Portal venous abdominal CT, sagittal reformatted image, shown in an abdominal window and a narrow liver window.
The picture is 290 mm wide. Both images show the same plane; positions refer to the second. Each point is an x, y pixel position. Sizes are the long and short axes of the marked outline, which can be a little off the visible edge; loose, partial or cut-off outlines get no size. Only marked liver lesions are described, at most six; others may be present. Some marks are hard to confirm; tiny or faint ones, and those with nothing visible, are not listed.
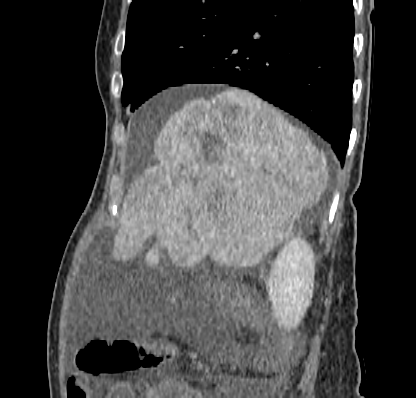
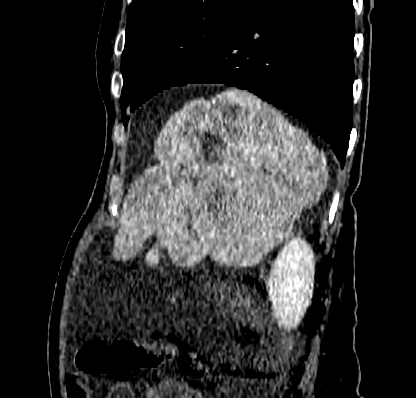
- Findings: There is a large hypoattenuating mass in the right liver lobe.
- Appearance: It is hypoattenuating to the liver parenchyma by about 20 HU (85 versus 105 HU). It enhances only in part, measuring from about 35 to 125 HU. Its outline is notched, as when neighboring lesions touch.
- Position: (202, 135).
- Impression: Large hypoattenuating mass in the right liver lobe.